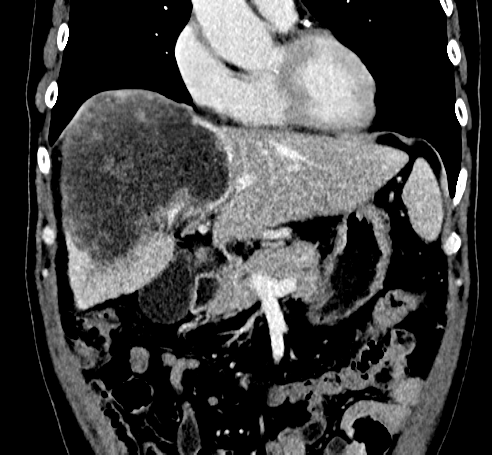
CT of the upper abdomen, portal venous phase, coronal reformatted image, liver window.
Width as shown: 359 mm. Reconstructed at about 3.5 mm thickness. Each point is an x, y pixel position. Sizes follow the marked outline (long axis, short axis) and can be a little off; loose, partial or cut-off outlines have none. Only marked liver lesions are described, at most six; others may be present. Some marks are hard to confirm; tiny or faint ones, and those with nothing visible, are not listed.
On this image: There is a large hypoattenuating, poorly enhancing mass mostly in the right hepatic lobe, abutting the liver capsule. It measures about 35 HU against about 90 HU in the liver around it. Position: (133, 154).
IMPRESSION: Large hypoattenuating, poorly enhancing mass mostly in the right hepatic lobe on this plane.